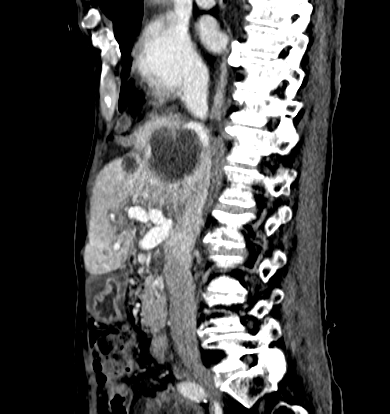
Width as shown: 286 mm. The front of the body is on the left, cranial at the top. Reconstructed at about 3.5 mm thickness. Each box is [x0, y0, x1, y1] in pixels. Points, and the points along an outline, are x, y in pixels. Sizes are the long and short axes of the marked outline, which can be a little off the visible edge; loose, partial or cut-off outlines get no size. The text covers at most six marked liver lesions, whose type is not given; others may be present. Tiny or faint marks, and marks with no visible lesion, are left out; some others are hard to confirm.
Abdominal CT, portal venous phase, sagittal reformat, narrow liver window (level 80, width 160 HU).
Description: Two focal liver lesions are marked on this plane. (1) 4.4 x 4.0 cm poorly enhancing, hypoattenuating lesion in the liver, within [148, 123, 201, 182]. (2) Round hypoattenuating, poorly enhancing lesion, in the left liver lobe, at (129, 164). This plane passes near its edge. Lesion 1 is hypoattenuating to the liver parenchyma by about 55 HU (45 versus 100 HU). It is well circumscribed.
Conclusion: Two liver lesions, the largest 4.4 cm on this plane.